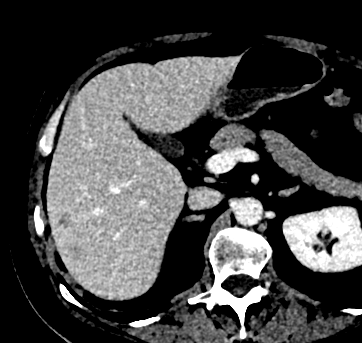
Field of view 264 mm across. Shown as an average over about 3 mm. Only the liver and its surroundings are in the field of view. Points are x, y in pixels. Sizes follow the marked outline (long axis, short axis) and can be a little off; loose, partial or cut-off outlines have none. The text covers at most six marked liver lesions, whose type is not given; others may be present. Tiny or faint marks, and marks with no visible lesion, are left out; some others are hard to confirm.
CT abdomen with intravenous contrast, portal venous phase, transverse slice, liver window, W 150 L 80.
This slice shows a hypoattenuating focal lesion in the right lobe. It is larger on the slices below. Position: (63, 220).